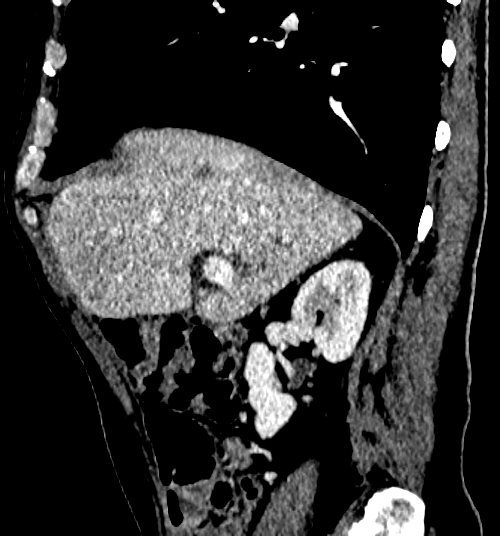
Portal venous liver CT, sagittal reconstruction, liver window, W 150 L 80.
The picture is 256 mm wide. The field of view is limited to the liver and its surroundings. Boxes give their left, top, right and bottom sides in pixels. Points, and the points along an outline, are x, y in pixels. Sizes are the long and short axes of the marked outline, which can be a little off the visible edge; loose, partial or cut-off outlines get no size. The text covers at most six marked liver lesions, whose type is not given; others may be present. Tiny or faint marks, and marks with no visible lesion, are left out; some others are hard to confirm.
There is an oval hypoattenuating, poorly enhancing lesion in the liver, measuring about 10 by 7 mm. It measures about 60 HU against about 105 HU in the liver around it. Position: left=194, top=164, right=212, bottom=179.